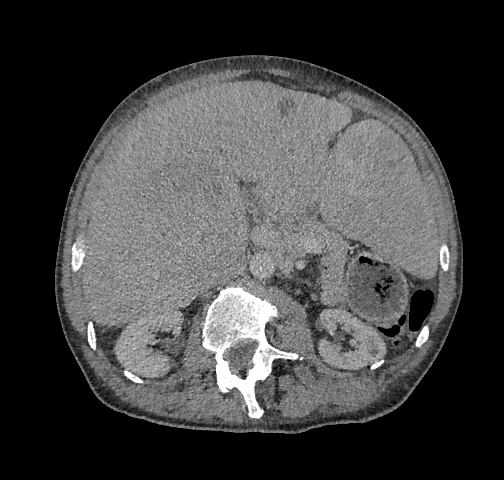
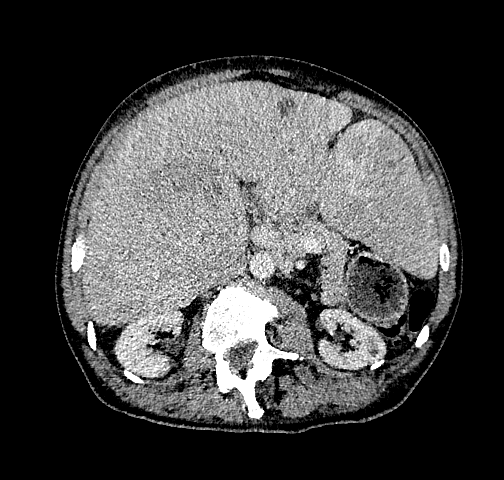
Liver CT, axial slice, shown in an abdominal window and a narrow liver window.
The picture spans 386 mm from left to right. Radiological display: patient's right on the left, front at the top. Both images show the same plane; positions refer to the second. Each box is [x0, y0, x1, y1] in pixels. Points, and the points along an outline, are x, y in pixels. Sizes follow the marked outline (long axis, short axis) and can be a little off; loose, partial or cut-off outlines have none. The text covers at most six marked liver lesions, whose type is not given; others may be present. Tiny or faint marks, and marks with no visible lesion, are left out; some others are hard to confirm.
This slice shows at least two marked liver lesions. (1) Lobulated faintly hypoattenuating lesion in the liver, at (200, 176). (2) Rounded hypoattenuating focal lesion, 16 x 15 mm, in the left lobe, outline 284,97 291,98 295,104 294,111 287,115 281,115 277,109 277,103. Lesion 1 measures about 55 HU against about 70 HU in the liver around it. It may consist of adjoining lesions.